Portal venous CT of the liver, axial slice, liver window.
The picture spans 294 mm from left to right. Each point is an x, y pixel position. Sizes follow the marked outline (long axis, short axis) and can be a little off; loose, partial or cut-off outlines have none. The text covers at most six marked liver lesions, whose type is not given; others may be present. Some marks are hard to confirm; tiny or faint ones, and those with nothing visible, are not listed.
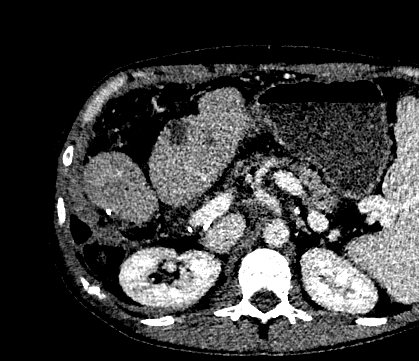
FINDINGS: Two focal liver lesions are marked on this slice. (1) Rounded poorly enhancing, hypoattenuating lesion, 17 x 15 mm, in the liver, at (177, 132). (2) Hypoattenuating lesion, in the liver, at (210, 140). This slice passes near its lower end. Lesion 1's attenuation is about 40 HU; the adjacent liver is about 95 HU.
IMPRESSION: Two liver lesions, the largest 1.7 cm on this slice.